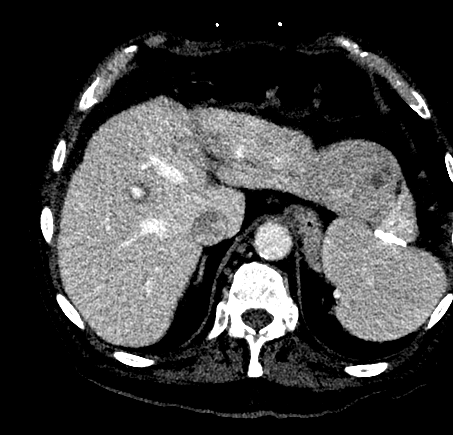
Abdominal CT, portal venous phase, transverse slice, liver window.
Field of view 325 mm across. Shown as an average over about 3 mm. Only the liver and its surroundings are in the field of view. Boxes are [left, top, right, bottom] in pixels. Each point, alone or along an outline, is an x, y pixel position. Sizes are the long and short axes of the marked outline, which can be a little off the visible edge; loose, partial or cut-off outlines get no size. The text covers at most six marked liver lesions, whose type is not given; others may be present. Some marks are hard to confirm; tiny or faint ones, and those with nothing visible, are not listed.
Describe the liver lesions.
A mass lesion with heterogeneous contrast enhancement is seen mainly in the left lobe; it measures about 6.3 x 4.9 cm on this slice.
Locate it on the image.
Outline: 345,140 362,140 379,146 392,157 396,164 398,172 398,189 395,202 391,210 378,221 366,223 355,219 341,204 338,198 338,188 329,184 322,173 321,161 323,157 337,144.